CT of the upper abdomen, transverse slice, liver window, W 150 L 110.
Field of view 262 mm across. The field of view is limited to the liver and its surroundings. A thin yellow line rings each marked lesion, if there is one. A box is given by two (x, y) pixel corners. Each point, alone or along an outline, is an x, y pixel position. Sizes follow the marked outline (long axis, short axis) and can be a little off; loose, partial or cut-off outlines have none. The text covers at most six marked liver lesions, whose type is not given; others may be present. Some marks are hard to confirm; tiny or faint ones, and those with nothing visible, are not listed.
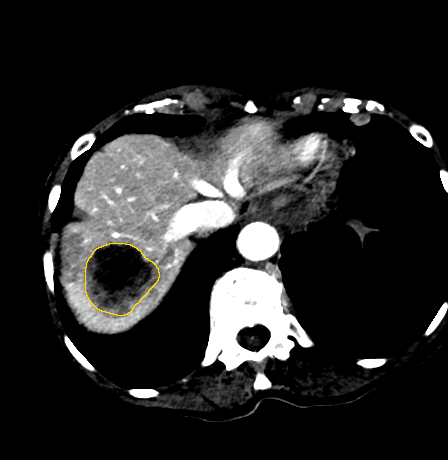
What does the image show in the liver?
Rounded hypoattenuating mass in the right hepatic lobe, about 44 x 42 mm.
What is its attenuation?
Its attenuation is about 40 HU; the adjacent liver is about 130 HU. It is heterogeneous.